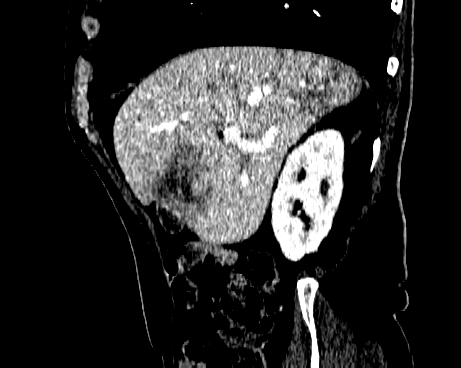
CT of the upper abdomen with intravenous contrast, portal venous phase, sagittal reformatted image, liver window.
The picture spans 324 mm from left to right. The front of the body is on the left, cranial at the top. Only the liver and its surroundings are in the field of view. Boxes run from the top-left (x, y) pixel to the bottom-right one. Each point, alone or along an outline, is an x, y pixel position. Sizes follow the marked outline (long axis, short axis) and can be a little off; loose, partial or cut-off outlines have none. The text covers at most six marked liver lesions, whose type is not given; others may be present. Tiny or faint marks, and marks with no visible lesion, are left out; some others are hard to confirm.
FINDINGS: There is a hypoattenuating mass in the right liver lobe, measuring about 48 by 42 mm. It measures about 75 HU against about 115 HU in the liver around it. It enhances only in part, measuring from about 30 to 115 HU. Its outline runs through 176,145 190,145 194,147 199,152 200,161 206,164 209,169 211,192 204,207 188,205 187,202 180,202 179,200 162,202 155,195 154,181 156,176 163,171 165,166 164,157 170,155.
Summary: Hypoattenuating mass, 4.8 cm, in the right liver lobe.